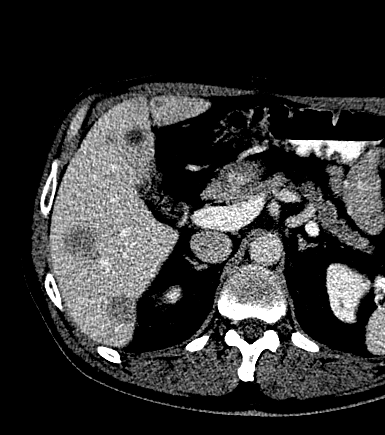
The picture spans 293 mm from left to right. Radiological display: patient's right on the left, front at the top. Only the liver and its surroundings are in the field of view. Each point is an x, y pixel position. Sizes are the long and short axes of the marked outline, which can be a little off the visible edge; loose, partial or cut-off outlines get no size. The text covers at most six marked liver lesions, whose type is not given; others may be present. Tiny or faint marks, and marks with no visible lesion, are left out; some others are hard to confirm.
CT of the upper abdomen with intravenous contrast, portal venous phase, axial slice, narrow liver window (level 90, width 180 HU).
On this image: This slice shows three marked liver lesions. (1) 29 by 24 mm hypoattenuating lesion in the right lobe, at (80, 241). (2) Rounded hypoattenuating lesion, 23 by 20 mm, in the right liver lobe, posteriorly, at (120, 308). (3) Rounded hypoattenuating, poorly enhancing lesion, 16 by 14 mm, in the right lobe, toward the front, at (134, 138). Lesion 1 measures about 75 HU against about 110 HU in the liver around it.
Impression: Multiple liver lesions in the right lobe, up to 2.9 cm here. All are hypoattenuating to the liver.